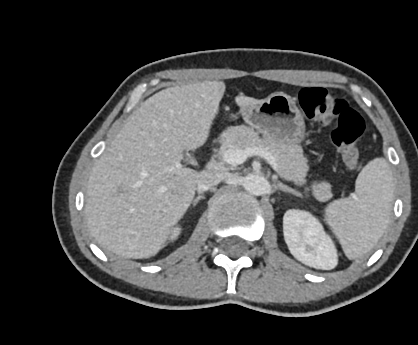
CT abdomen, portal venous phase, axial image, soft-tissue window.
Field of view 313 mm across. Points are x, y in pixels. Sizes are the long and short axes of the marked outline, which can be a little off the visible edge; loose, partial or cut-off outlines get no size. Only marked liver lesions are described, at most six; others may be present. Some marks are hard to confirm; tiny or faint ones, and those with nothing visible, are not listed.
On this image: Hypoattenuating focal lesion in the right lobe. This slice passes near its lower end. Position: (120, 190).
Impression: Hypoattenuating focal lesion in the right lobe on this slice.